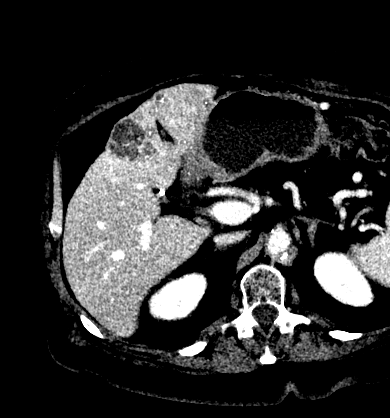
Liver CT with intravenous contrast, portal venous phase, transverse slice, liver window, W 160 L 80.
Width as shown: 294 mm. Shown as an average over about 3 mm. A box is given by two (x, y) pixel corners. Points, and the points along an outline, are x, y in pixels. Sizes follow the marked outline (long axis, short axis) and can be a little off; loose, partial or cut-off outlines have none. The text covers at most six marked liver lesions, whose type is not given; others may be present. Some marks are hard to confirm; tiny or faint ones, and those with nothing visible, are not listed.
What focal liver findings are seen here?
Hypoattenuating mass lesion in the right liver lobe, toward the front, subcapsular.
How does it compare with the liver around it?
It measures about 50 HU against about 120 HU in the liver around it. It is partially enhancing, ranging from about 25 to 100 HU.
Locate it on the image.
Position: (128, 140).